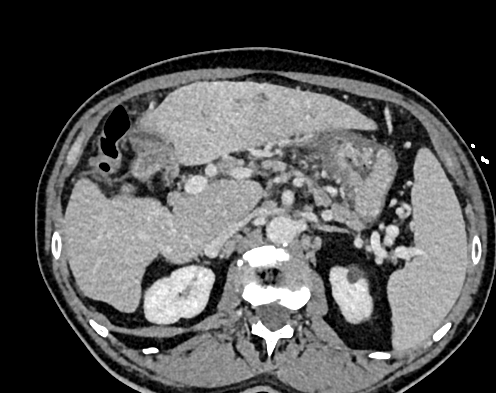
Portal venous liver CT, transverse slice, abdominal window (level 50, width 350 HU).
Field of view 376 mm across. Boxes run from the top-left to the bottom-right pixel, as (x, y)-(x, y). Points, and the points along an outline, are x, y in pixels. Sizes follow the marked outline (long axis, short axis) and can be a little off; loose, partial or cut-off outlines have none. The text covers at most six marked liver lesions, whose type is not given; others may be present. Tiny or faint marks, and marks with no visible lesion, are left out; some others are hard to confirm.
{"findings": "A hypoattenuating lesion is seen in the left lobe. It is larger on the slices above.", "position": "(261, 98).", "impression": "Hypoattenuating lesion in the left lobe."}